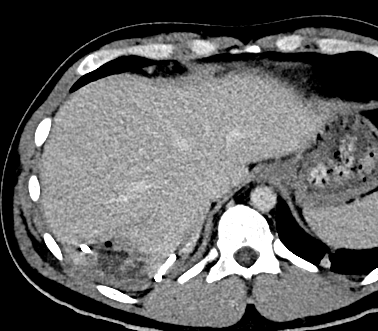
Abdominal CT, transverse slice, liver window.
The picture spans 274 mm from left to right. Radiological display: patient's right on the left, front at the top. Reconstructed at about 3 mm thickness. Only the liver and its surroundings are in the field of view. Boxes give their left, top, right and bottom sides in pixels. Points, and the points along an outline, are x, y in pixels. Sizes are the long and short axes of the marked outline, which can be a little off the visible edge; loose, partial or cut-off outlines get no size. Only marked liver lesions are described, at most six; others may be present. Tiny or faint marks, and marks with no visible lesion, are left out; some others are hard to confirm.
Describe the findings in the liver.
This slice shows a hypoattenuating lesion in the right hepatic lobe, posteriorly.
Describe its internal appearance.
Its attenuation is about 40 HU; the adjacent liver is about 80 HU. Its attenuation is heterogeneous, from about 5 to 70 HU.
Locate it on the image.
It lies at (122, 262).